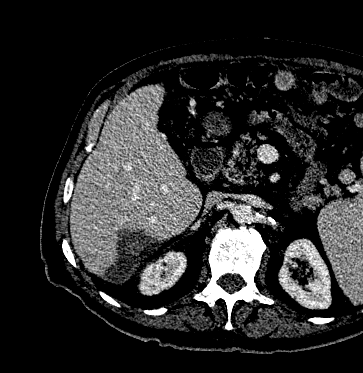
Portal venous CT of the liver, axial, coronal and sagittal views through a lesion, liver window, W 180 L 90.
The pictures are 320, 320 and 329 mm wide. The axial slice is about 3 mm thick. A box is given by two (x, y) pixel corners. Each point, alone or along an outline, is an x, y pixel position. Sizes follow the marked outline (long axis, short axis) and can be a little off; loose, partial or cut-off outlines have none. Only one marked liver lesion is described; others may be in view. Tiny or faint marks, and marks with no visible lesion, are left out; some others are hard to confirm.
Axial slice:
A hypoattenuating, poorly enhancing lesion is seen in the right lobe, posteriorly. Its attenuation is about 35 HU; the adjacent liver is about 95 HU. Position: (132, 245).
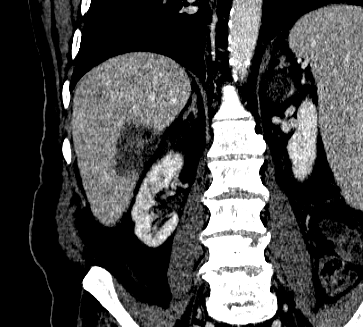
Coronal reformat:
5.0 x 3.6 cm. Its outline runs through (126, 124) (143, 125) (151, 128) (157, 136) (157, 147) (152, 154) (152, 156) (141, 168) (136, 170) (135, 172) (131, 172) (124, 175) (119, 175) (116, 172) (115, 168) (116, 144) (120, 131).
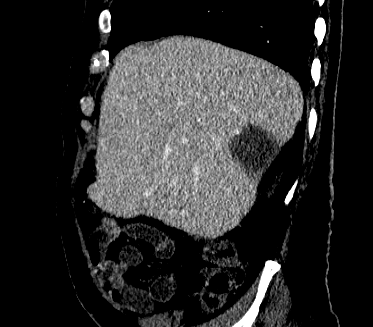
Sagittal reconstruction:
4.6 x 4.0 cm. Its edge follows (248, 125) (253, 125) (261, 128) (271, 137) (273, 143) (272, 156) (268, 161) (267, 165) (259, 174) (255, 176) (251, 176) (246, 173) (246, 171) (239, 163) (234, 160) (229, 149) (229, 144) (233, 137) (239, 134) (243, 130) (243, 128).
Summary: Hypoattenuating, poorly enhancing lesion in the right lobe.